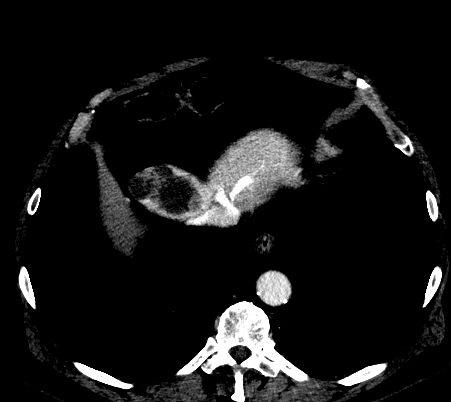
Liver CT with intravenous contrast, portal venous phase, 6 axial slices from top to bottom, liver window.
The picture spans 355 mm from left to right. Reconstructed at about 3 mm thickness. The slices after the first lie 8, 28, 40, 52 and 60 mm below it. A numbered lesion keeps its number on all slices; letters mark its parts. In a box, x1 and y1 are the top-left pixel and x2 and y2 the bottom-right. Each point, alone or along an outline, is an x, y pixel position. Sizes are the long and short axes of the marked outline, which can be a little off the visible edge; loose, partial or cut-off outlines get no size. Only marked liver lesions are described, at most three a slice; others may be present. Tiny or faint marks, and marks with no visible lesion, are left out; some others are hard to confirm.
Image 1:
(1) A hypoattenuating lesion is seen in the liver, abutting the liver capsule; it measures about 59 x 33 mm on this slice. Its attenuation is about 40 HU; the adjacent liver is about 135 HU. It enhances only in part. Location on the image: x1=129 y1=167 x2=200 y2=214.
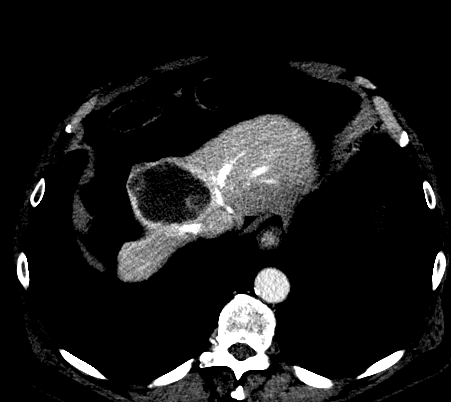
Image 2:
(1) Oval poorly enhancing, hypoattenuating mass in the liver, about 66 x 48 mm. It measures about 40 HU against about 130 HU in the liver around it. Location on the image: x1=129 y1=162 x2=210 y2=223.
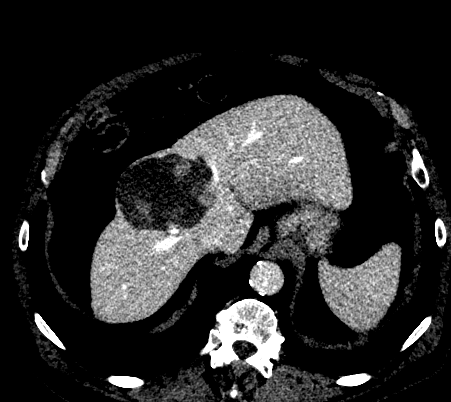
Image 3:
(1) There is a hypoattenuating lesion in the liver, subcapsular, measuring about 79 x 60 mm. Its attenuation is about 45 HU; the adjacent liver is about 130 HU. It enhances only in part. Location on the image: x1=116 y1=154 x2=213 y2=230.
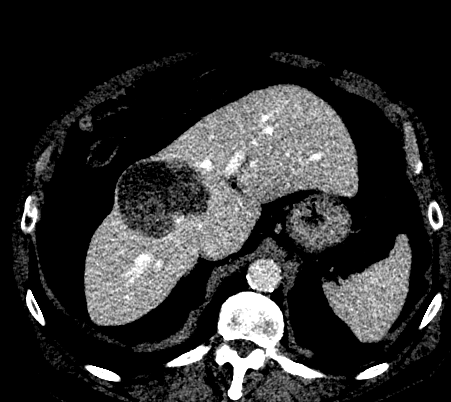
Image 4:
(1) There is a hypoattenuating mass lesion in the liver, measuring about 73 x 60 mm. Its attenuation is about 55 HU; the adjacent liver is about 130 HU. It enhances only in part. It lies within x1=117 y1=161 x2=209 y2=237.
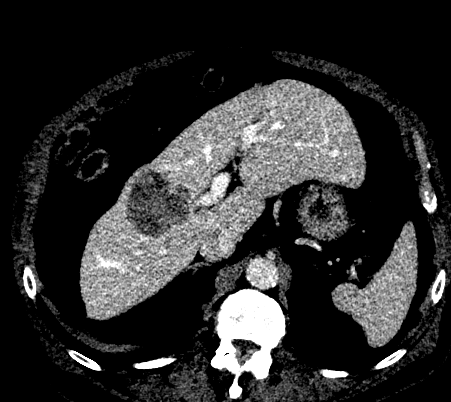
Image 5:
(1) A rounded hypoattenuating mass lesion is seen in the liver; it measures about 53 x 50 mm on this slice. Its attenuation is about 75 HU; the adjacent liver is about 125 HU. Its bounding box is x1=127 y1=171 x2=189 y2=236.
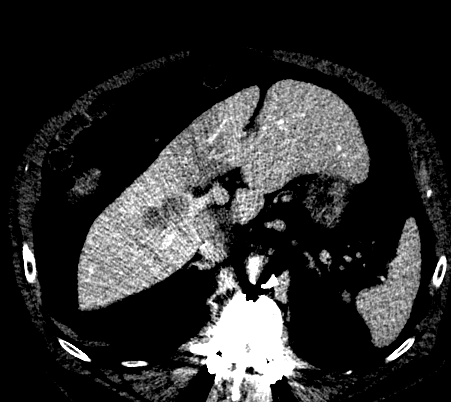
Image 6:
(1) There is a hypoattenuating lesion in the liver. It is larger on the slices above. It measures about 90 HU against about 140 HU in the liver around it. It lies at (154, 217).
IMPRESSION: One liver lesion is marked in the scan in both lobes. It has a longest axial diameter of 79 mm over all slices, spans 70 mm from top to bottom and holds about 170 mL.